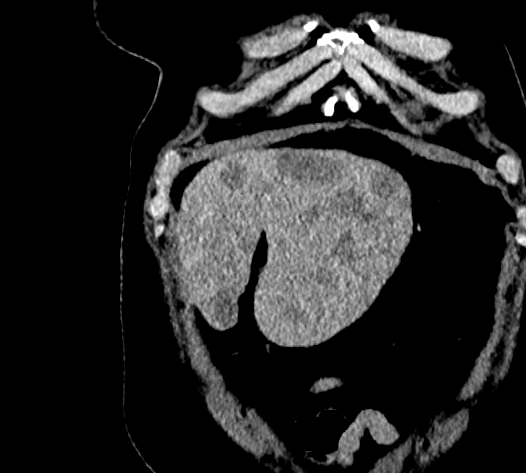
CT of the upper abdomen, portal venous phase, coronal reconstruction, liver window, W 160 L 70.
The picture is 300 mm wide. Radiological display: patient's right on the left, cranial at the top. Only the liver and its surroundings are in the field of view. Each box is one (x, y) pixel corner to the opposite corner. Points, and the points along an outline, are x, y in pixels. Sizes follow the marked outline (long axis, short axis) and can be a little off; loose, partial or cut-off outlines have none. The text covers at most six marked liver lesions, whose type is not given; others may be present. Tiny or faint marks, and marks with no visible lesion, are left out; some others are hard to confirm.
- Findings: This plane shows six marked areas, which belong to five liver lesions. (1a) Large hypoattenuating part, in the left liver lobe, at (344, 203). (2) 2.1 x 1.7 cm hypoattenuating focal lesion in the liver, subcapsular, outline 225,288 232,288 235,291 236,313 231,322 216,320 209,308 211,296 219,289. (1b) Ovoid faintly hypoattenuating part, 2.0 x 1.4 cm, in the left liver lobe, outline 345,230 351,231 355,237 356,255 350,262 341,264 335,259 332,253 332,247 336,238. (3) Hypoattenuating focal lesion, 1.5 x 1.4 cm, in the liver, outline 235,165 244,168 246,178 241,187 231,190 224,185 222,174 227,168 234,167. (4) Slightly hypoattenuating lesion, in the left lobe, at (321, 276). (5) Hypoattenuating lesion, in the left hepatic lobe, at (382, 186).
- Appearance: Part 1a is hypoattenuating to the liver parenchyma by about 20 HU (60 versus 80 HU). It may consist of adjoining lesions.
- Impression: Multiple liver lesions. All are hypoattenuating to the liver.